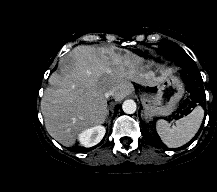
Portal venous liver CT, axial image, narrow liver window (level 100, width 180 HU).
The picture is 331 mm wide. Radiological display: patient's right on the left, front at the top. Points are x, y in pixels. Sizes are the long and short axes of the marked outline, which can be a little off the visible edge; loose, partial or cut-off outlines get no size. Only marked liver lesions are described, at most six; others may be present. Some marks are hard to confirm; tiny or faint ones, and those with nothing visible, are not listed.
On this image: This slice shows a large lobulated hypoattenuating lesion in the left lobe. It is larger on the slices below. It measures about 85 HU against about 105 HU in the liver around it. It could be a cluster of lesions or two adjacent lesions that have merged. It lies at (133, 62).
Conclusion: Large lobulated hypoattenuating lesion in the left lobe.